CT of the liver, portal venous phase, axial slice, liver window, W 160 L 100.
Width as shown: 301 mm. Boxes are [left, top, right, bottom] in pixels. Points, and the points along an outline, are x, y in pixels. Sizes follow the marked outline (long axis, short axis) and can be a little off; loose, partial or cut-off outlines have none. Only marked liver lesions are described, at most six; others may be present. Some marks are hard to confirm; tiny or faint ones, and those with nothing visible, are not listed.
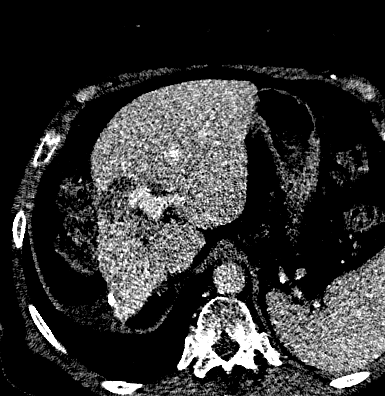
On this image: Hypoattenuating lesion in the liver, about 37 x 26 mm. It measures about 65 HU against about 105 HU in the liver around it. It is partially enhancing, ranging from about 25 to 105 HU. Its outline runs through 120,177 125,177 129,179 133,184 133,189 129,194 128,198 129,213 122,220 110,221 102,214 98,207 98,203 102,194 107,190 108,186 115,179.
Impression: Hypoattenuating lesion in the liver, up to 3.7 cm here.